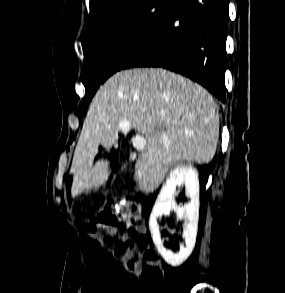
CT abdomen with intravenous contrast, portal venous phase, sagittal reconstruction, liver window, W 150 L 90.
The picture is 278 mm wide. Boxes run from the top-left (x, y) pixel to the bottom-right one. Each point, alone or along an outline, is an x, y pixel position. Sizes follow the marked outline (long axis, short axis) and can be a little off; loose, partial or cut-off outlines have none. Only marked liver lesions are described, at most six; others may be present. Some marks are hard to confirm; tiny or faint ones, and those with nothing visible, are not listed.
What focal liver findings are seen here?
Hypoattenuating lesion in the right lobe, about 12 by 10 mm.
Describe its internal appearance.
Its attenuation is about 90 HU; the adjacent liver is about 110 HU.
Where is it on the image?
Its edge follows 158,121 163,123 164,128 162,130 159,130 158,132 155,132 154,127.